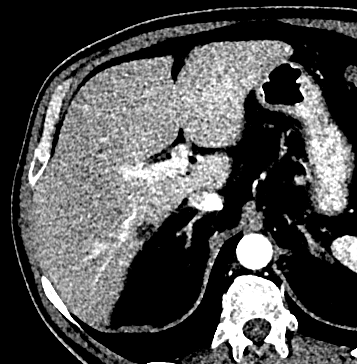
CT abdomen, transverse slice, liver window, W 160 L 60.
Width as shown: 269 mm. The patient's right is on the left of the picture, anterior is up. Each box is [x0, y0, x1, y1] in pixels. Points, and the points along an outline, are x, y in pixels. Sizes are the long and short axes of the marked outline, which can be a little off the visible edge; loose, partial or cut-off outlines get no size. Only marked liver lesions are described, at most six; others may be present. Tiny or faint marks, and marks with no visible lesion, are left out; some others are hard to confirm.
An ovoid hypoattenuating lesion is seen in the right liver lobe, subcapsular; it measures about 16 by 11 mm on this slice. It measures about 5 HU against about 80 HU in the liver around it. It is well defined. Outline: 143,222 152,223 154,225 154,229 152,233 148,236 144,238 139,238 137,237 136,228.